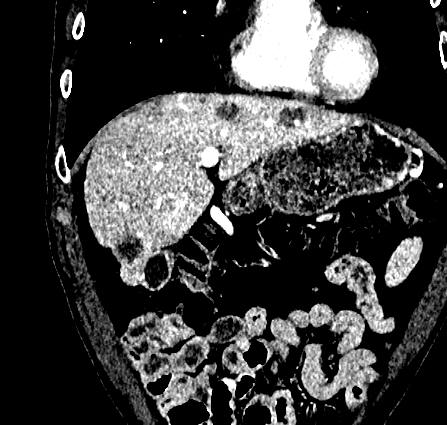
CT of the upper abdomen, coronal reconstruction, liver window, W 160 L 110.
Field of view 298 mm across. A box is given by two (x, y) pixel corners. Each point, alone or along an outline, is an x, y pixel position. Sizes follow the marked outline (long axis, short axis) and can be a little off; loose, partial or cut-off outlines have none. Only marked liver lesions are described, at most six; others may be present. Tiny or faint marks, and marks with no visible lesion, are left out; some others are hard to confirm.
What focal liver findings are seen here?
Three focal liver lesions are marked on this plane. (1) 2.0 x 1.9 cm round hypoattenuating lesion in the right liver lobe, subcapsular, within (115, 234)-(143, 263). (2) Hypoattenuating focal lesion, 1.8 x 1.4 cm, in the left lobe, within (278, 107)-(304, 127). (3) Hypoattenuating focal lesion, in the left lobe, at (225, 111). Only its margin lies in this plane.
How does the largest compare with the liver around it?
Lesion 1 is hypoattenuating to the liver parenchyma by about 90 HU (50 versus 140 HU).